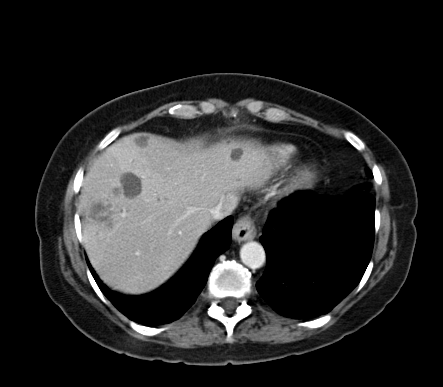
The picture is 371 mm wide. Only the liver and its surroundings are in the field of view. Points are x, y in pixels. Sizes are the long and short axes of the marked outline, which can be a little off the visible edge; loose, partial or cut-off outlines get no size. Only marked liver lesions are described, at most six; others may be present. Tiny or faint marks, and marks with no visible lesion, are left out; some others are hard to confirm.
CT of the liver, axial image, soft-tissue window, W 400 L 50.
Findings: This slice shows four marked liver lesions. (1) 24 x 21 mm hypoattenuating focal lesion in the right liver lobe, at (130, 185). (2) Oval hypoattenuating lesion, 25 x 18 mm, in the right liver lobe, at (99, 213). (3) 12 x 10 mm hypoattenuating focal lesion in the liver, subcapsular, at (141, 141). (4) Hypoattenuating lesion, 11 x 9 mm, in the left liver lobe, at (236, 154). Lesion 1 is hypoattenuating to the liver parenchyma by about 105 HU (10 versus 115 HU). It is heterogeneous, ranging from about 0 to 65 HU. It is well circumscribed.
Impression: Four liver lesions in both lobes, the largest 2.5 cm on this slice. All are hypoattenuating to the liver.